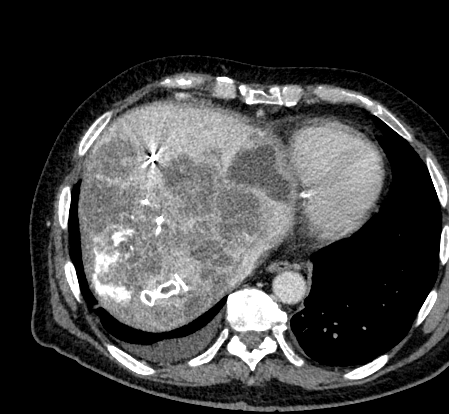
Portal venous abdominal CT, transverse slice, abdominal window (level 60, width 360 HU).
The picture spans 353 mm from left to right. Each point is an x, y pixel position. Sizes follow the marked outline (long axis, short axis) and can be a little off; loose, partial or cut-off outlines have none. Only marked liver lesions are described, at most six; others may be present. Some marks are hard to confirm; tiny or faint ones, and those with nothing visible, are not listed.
FINDINGS: This slice shows two marked areas that join into one lesion outside it. (1a) Lobulated heterogeneous part in the liver, subcapsular, 18.2 x 14.6 cm overall, at (142, 253). (1b) 0.9 cm hypoattenuating part in the left hepatic lobe, at (254, 137). Part 1a is heterogeneous, ranging from about 25 to 215 HU. It may consist of adjoining lesions. A markedly hyperattenuating focus of over 1000 HU lies within it.